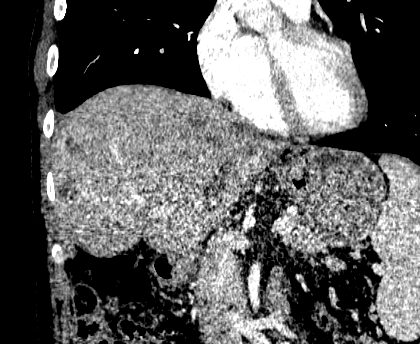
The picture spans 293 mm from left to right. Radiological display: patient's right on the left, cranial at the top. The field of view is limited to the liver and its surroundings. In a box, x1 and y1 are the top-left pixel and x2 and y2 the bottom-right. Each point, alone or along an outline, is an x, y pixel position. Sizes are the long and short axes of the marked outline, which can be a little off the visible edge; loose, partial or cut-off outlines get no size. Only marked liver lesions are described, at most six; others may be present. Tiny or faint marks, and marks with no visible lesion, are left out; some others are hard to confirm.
CT of the liver, coronal reformat, liver window, W 200 L 70.
This plane shows eight marked areas, which belong to seven liver lesions. (1a) Hypoattenuating part, in the liver, at (215, 186). (2) Rounded hypoattenuating lesion, 13 by 12 mm, in the right lobe, outline 65,182 70,182 74,186 76,192 74,197 66,198 62,197 60,194 60,186. (3) Oval hypoattenuating lesion, in the liver, at (213, 140). Only its margin lies in this plane. (4) Oval hypoattenuating lesion, 12 by 8 mm, in the right lobe, outline 68,138 72,138 77,143 79,148 78,151 71,152 68,150 66,147 66,141. (5) Hypoattenuating lesion in the liver, at (194, 120). This plane passes near its edge. (1b) Hypoattenuating part in the liver, at (226, 166). Part 1a is hypoattenuating to the liver parenchyma by about 45 HU (45 versus 90 HU).